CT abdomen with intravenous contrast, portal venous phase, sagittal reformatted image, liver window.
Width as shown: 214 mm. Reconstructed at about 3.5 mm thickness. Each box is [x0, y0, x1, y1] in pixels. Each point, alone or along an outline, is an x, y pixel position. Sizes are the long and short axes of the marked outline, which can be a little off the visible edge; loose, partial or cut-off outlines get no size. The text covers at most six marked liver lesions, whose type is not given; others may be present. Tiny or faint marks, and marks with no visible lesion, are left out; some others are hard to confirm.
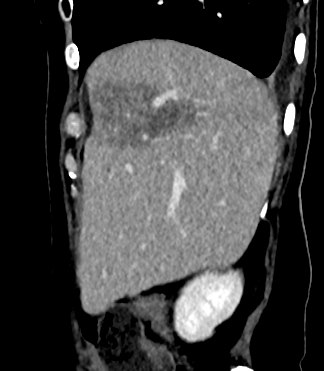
There is a hypoattenuating mass lesion in the right liver lobe, measuring about 71 x 43 mm. It measures about 75 HU against about 100 HU in the liver around it. Its bounding box is [90, 80, 194, 146].